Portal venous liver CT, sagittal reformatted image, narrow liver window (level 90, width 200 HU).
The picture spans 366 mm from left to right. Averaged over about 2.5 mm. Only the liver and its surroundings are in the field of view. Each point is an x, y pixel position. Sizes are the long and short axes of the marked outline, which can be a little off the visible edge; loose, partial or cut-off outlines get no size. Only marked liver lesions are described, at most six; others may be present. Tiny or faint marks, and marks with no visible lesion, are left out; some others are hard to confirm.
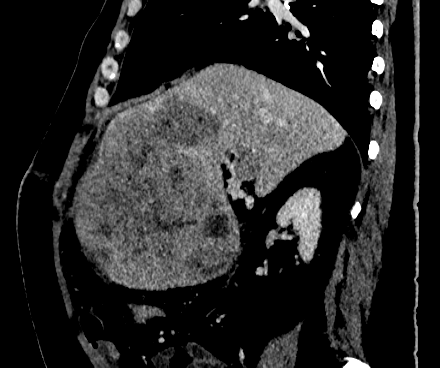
Findings: Large lobulated hypoattenuating mass in the liver, subcapsular. It measures about 65 HU against about 95 HU in the liver around it. Its outline is notched, as when neighboring lesions touch. It lies at (156, 227).
Conclusion: Large lobulated hypoattenuating mass in the liver.